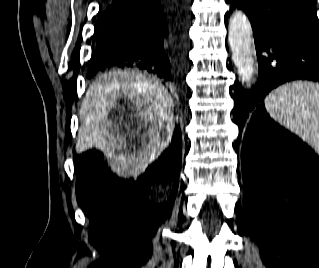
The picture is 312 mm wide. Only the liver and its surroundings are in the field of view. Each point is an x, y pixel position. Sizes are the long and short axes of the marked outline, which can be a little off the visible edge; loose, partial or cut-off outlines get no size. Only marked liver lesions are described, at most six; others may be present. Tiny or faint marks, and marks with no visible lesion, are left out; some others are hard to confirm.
Abdominal CT with intravenous contrast, portal venous phase, coronal reformat, liver window.
Description: Large hypoattenuating mass in the right liver lobe. It is hypoattenuating to the liver parenchyma by about 30 HU (70 versus 100 HU). It enhances only in part, measuring from about 30 to 100 HU. Location on the image: (132, 132).
Summary: Large hypoattenuating mass in the right liver lobe.